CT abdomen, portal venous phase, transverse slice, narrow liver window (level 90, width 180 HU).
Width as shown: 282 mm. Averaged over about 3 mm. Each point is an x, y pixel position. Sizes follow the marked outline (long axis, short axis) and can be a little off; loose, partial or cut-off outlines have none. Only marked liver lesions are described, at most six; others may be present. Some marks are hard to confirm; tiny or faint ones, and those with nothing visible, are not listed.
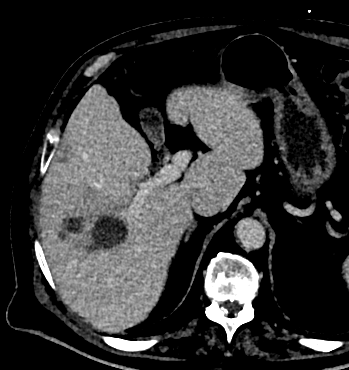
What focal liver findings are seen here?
Hypoattenuating mass in the right lobe.
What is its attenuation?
It is hypoattenuating to the liver parenchyma by about 55 HU (40 versus 95 HU). It is partially enhancing, ranging from about 20 to 90 HU.
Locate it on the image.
It lies at (102, 232).